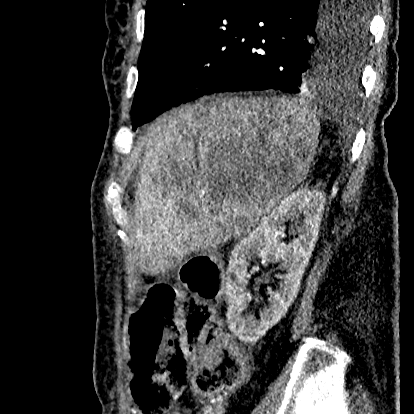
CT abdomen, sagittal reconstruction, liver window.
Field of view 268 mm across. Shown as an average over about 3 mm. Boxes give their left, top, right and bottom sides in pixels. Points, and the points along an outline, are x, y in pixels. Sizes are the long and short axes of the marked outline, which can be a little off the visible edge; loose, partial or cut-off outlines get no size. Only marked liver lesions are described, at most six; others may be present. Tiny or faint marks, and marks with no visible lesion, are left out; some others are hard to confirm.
Findings: A large mass lesion is seen in the right hepatic lobe. Location on the image: (195, 170).
Impression: Large mass lesion in the right hepatic lobe on this plane.